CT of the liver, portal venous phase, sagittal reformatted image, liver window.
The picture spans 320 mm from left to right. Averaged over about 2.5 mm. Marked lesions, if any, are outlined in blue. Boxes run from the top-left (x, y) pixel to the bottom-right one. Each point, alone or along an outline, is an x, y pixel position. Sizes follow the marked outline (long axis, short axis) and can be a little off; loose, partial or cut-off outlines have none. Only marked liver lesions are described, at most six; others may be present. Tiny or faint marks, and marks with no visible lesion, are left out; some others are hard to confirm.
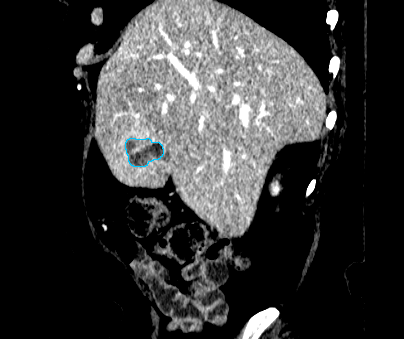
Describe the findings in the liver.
There is a hypoattenuating lesion in the right liver lobe, toward the front, measuring about 3.0 x 2.2 cm.
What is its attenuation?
Its attenuation is about 60 HU; the adjacent liver is about 110 HU. It is partially enhancing, ranging from about 30 to 110 HU.